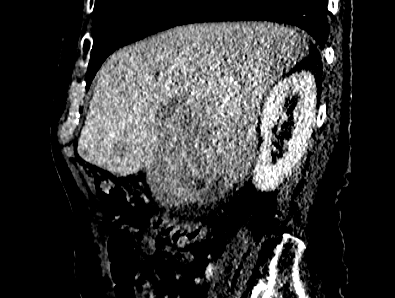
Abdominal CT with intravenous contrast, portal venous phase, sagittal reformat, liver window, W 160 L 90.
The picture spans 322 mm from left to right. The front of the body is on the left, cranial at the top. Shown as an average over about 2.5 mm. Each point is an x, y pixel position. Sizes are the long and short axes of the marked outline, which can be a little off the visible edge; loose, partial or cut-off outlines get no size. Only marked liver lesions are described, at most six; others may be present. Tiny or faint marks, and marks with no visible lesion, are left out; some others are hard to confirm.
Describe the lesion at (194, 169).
Large lobulated hypoattenuating mass mainly in the right lobe. Its attenuation is about 85 HU; the adjacent liver is about 105 HU. It shows heterogeneous contrast enhancement, from about 50 to 115 HU. It could be a cluster of lesions or two adjacent lesions that have merged.
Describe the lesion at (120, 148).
Rounded hypoattenuating lesion in the liver. This plane passes near its edge. Its attenuation is about 90 HU; the adjacent liver is about 115 HU.